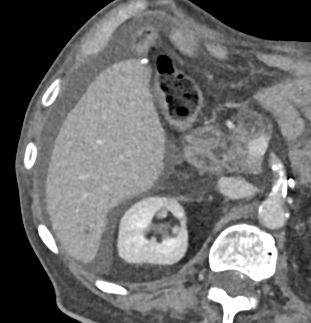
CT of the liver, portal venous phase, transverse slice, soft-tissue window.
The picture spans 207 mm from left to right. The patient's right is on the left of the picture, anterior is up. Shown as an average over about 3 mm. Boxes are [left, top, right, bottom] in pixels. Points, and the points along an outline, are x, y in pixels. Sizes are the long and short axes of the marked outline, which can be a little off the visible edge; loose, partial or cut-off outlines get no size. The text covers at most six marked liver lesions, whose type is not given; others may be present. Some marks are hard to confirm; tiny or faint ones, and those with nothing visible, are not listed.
This slice shows a hypoattenuating focal lesion in the right hepatic lobe, toward the back. This slice passes near its lower end. Position: (86, 230).